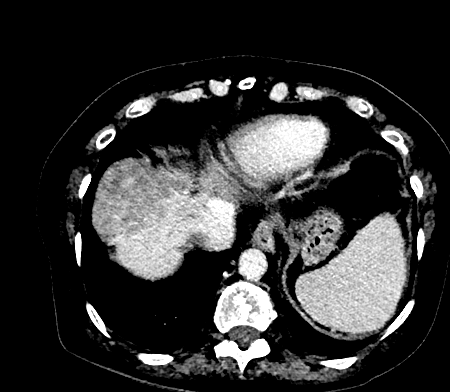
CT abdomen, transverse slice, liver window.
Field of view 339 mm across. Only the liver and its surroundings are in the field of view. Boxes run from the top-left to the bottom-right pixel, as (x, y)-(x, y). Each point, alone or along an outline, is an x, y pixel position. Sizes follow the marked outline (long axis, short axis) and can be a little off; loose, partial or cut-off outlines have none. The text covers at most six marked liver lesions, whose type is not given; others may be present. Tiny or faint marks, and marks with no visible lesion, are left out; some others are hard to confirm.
FINDINGS: This slice shows at least two marked liver lesions. (1) Large lesion, mostly in the right hepatic lobe, at (162, 186). (2) Focal lesion in the right lobe, at (129, 226).
Impression: Multiple liver lesions in the right lobe.